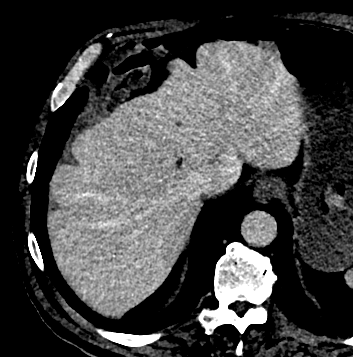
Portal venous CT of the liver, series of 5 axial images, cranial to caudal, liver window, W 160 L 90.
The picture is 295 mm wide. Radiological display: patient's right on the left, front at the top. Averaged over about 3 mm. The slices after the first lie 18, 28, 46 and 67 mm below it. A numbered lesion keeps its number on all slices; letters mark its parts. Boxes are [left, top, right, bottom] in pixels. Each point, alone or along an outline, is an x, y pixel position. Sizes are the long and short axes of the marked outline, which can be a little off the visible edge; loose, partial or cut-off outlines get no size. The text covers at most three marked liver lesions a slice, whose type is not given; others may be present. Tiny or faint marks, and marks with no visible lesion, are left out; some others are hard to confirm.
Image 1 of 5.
(1) A hypoattenuating lesion is seen in the liver; it measures about 9 by 6 mm on this slice. At this size it is too small to characterize. It lies within [176, 158, 182, 167].
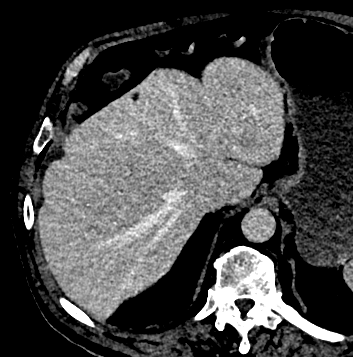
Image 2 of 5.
(2) A hypoattenuating lesion is seen in the liver; it measures about 8 by 6 mm on this slice. It is too small to characterize. Its bounding box is [132, 92, 138, 100].
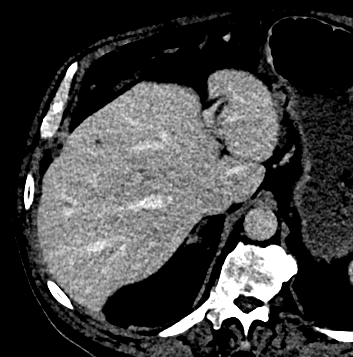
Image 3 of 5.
(3) Hypoattenuating lesion in the right liver lobe, about 5 mm. It is too small to characterize. Position: [95, 140, 100, 143].
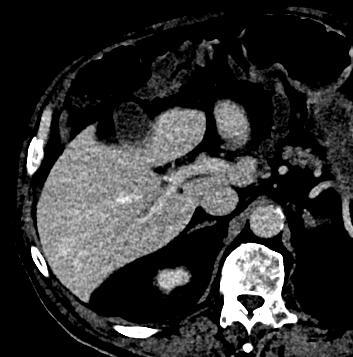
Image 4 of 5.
(4) A hypoattenuating focal lesion is seen in the liver; it measures about 6 mm on this slice. It is too small to characterize. Its bounding box is [177, 187, 183, 193].
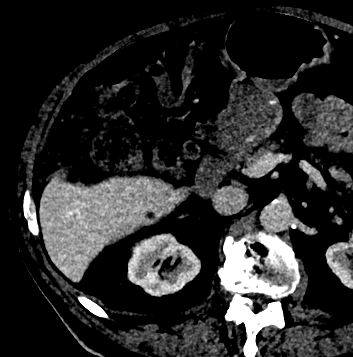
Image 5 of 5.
(5) There is a hypoattenuating focal lesion in the right hepatic lobe, measuring about 7 mm. At this size it is too small to characterize. Position: [146, 212, 153, 218].
Summary: These slices show five marked liver lesions.